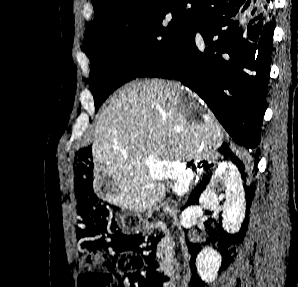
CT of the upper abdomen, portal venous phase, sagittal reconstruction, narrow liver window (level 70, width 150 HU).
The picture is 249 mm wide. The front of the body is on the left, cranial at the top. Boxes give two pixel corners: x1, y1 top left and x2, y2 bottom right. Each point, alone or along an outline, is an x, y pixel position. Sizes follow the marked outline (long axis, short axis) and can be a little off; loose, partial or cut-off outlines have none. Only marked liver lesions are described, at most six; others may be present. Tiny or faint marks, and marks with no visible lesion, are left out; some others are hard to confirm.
Findings: Two marked liver lesions are seen on this plane. (1) Ovoid hypoattenuating, poorly enhancing mass lesion, 32 by 22 mm, in the right lobe, toward the back, subcapsular, within x1=176 y1=90 x2=206 y2=124. (2) Hypoattenuating lesion, 22 by 18 mm, in the liver, within x1=96 y1=174 x2=118 y2=196. Lesion 1 measures about 55 HU against about 95 HU in the liver around it.
Conclusion: Two liver lesions, the largest 3.2 cm on this plane.